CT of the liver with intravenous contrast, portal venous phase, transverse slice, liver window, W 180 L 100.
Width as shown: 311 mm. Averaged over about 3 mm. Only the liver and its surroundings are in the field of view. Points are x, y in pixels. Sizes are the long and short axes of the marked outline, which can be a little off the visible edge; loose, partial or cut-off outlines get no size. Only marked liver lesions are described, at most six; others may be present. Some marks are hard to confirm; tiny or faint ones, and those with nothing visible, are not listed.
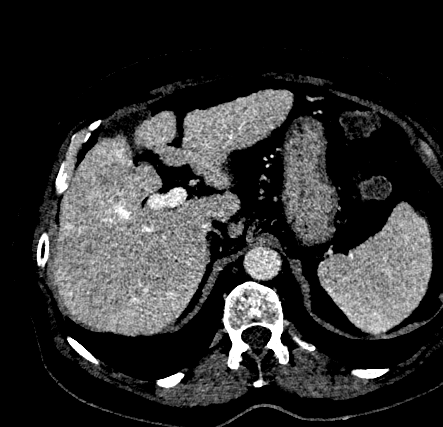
On this image: Faintly hypoattenuating lesion in the right liver lobe, about 23 by 16 mm. It measures about 105 HU against about 120 HU in the liver around it. Location on the image: (113, 177).
IMPRESSION: Faintly hypoattenuating lesion, 2.3 cm, in the right liver lobe.